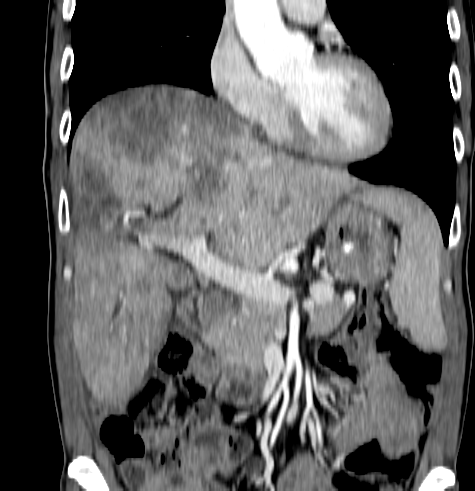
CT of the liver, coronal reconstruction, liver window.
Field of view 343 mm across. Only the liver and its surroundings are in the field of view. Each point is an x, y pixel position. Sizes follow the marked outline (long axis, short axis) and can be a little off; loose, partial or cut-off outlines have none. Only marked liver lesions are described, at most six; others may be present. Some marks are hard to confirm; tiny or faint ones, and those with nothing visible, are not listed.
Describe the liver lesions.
There are four marked areas on this plane; they are parts of three liver lesions. (1a) Large lobulated hypoattenuating part, in the liver, subcapsular, at (154, 124). (1b) 5.9 x 3.0 cm hypoattenuating part in the right liver lobe, at (98, 203). (2) 1.5 x 1.3 cm round faintly hypoattenuating lesion in the right lobe, at (143, 285). (3) Hypoattenuating lesion, in the left liver lobe, at (284, 203).
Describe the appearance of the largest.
Part 1a measures about 60 HU against about 90 HU in the liver around it. It may consist of adjoining lesions.